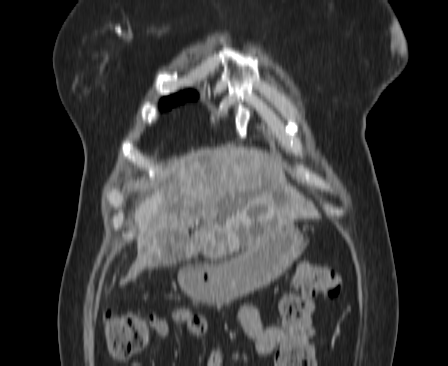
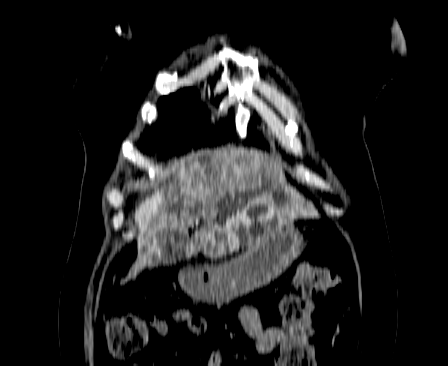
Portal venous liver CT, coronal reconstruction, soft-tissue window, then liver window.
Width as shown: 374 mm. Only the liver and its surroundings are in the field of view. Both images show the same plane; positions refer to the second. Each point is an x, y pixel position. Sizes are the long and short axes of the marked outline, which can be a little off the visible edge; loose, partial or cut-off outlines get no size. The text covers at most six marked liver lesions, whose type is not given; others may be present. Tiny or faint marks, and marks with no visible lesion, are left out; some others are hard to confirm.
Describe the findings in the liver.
This plane shows a large mildly hypoattenuating mass lesion in the left hepatic lobe.
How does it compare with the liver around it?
It measures about 50 HU against about 65 HU in the liver around it. It enhances only in part, measuring from about 20 to 80 HU. It could be a cluster of lesions or two adjacent lesions that have merged.
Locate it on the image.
Location on the image: (186, 199).